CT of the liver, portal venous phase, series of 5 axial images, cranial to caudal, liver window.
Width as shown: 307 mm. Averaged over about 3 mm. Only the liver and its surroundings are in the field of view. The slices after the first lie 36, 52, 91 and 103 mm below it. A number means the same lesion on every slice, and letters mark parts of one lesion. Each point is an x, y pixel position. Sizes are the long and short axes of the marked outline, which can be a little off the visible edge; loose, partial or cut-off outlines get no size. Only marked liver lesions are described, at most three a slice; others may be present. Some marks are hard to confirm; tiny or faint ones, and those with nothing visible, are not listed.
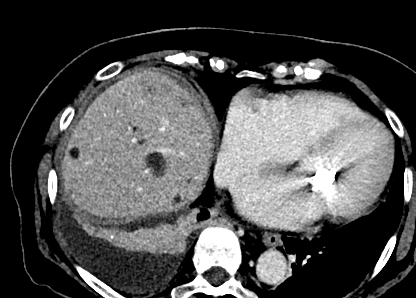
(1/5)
Three marked liver lesions are seen on this slice. (1) Hypoattenuating lesion, 18 x 13 mm, in the liver, at (155, 161). (2) Hypoattenuating lesion, 8 mm, in the right liver lobe, at (74, 152). (3) Hypoattenuating lesion, 6 mm, in the liver, at (177, 199). Lesions 2 and 3 are too small to characterize. Lesion 1's attenuation is about 15 HU; the adjacent liver is about 85 HU.
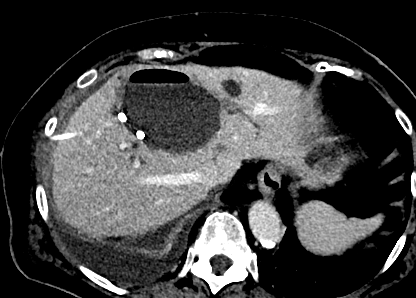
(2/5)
This slice shows at least two marked liver lesions. (4) Ovoid hypoattenuating lesion, 78 x 57 mm, in the liver, at (160, 106). (5) Hypoattenuating lesion, 15 x 12 mm, in the left lobe, at (232, 88). Lesion 4 is hypoattenuating to the liver parenchyma by about 65 HU (20 versus 85 HU). It is heterogeneous.
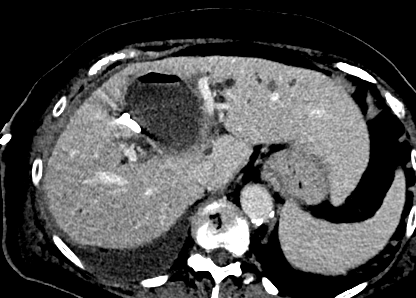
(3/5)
One marked liver lesion appears as at least two separate parts on this slice. (4a) 65 x 45 mm oval hypoattenuating part in the liver, at (161, 103). (4b) Hypoattenuating part, 6 mm, in the liver, at (207, 151). Part 4a measures about 20 HU against about 80 HU in the liver around it. Its attenuation is heterogeneous.
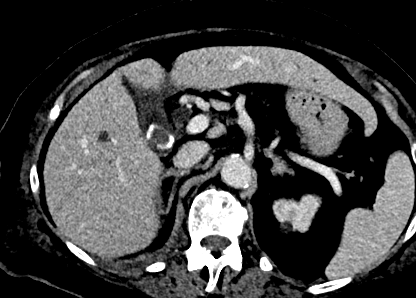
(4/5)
(6) This slice shows a hypoattenuating lesion in the right hepatic lobe, about 9 mm. Location on the image: (103, 137).
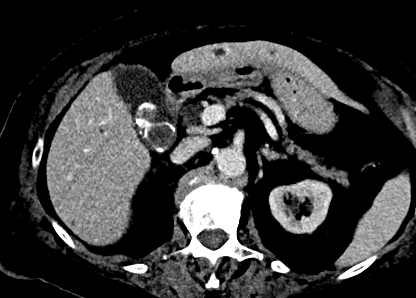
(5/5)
This slice shows two marked liver lesions. (7) Hypoattenuating focal lesion, 8 x 6 mm, in the left hepatic lobe, at (218, 51). (8) 5 mm hypoattenuating focal lesion in the left liver lobe, at (272, 52). Both are too small to characterize.
Conclusion: The scan holds more than 15 marked liver lesions in both lobes. The largest has a longest axial diameter of 84 mm over all slices, spans 68 mm from top to bottom and holds about 140 mL.